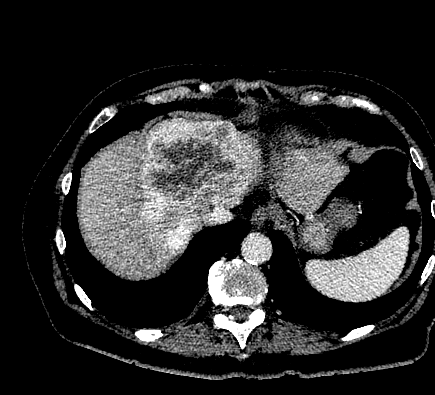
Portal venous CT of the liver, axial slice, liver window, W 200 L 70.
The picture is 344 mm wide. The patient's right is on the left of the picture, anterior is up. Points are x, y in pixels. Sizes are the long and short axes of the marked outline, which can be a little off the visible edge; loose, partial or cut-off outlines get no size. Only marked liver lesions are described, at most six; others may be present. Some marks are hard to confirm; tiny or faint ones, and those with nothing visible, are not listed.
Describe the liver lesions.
This slice shows two marked areas that join into one lesion outside it. (1a) Large part with heterogeneous contrast enhancement in the liver, at (186, 162). (1b) Hyperattenuating part, in the right liver lobe, at (177, 236).
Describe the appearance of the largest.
Part 1a enhances only in part, measuring from about 15 to 130 HU.